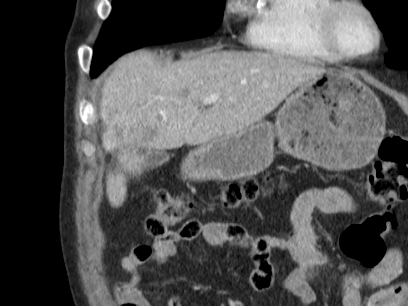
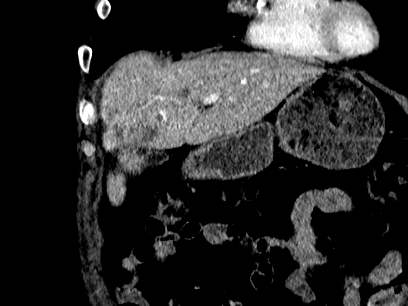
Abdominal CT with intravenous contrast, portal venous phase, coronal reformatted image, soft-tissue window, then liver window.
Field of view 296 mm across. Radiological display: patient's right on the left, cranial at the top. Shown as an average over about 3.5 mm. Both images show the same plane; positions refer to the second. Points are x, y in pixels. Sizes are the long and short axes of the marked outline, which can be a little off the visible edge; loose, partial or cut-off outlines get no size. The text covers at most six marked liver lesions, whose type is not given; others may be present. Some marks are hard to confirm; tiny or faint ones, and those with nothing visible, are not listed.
Findings: Two focal liver lesions are marked on this plane. (1) 1.4 x 1.3 cm rounded hypoattenuating focal lesion in the liver, at (147, 132). (2) Hypoattenuating lesion, 0.8 cm, in the liver, at (185, 92). At this size, lesion 2 is too small to characterize. Lesion 1 is hypoattenuating to the liver parenchyma by about 30 HU (70 versus 100 HU).
Impression: Multiple liver lesions, up to 1.4 cm here.